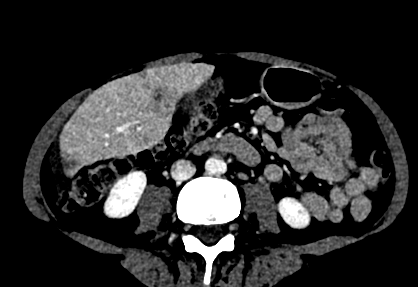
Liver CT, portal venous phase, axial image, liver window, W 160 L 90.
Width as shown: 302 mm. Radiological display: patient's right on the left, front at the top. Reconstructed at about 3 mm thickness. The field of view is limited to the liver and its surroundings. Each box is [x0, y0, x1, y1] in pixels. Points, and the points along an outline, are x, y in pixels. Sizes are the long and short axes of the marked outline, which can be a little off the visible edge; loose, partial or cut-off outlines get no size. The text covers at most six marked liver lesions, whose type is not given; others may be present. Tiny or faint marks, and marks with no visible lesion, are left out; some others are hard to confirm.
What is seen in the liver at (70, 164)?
Hypoattenuating lesion in the right hepatic lobe, about 8 mm.
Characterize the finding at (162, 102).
Mildly hypoattenuating lesion in the liver. It is hypoattenuating to the liver parenchyma by about 15 HU (85 versus 100 HU).